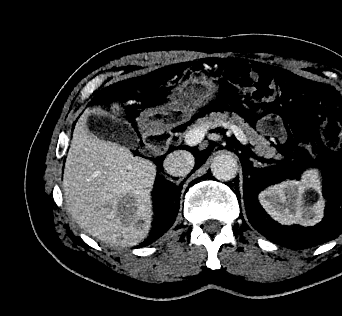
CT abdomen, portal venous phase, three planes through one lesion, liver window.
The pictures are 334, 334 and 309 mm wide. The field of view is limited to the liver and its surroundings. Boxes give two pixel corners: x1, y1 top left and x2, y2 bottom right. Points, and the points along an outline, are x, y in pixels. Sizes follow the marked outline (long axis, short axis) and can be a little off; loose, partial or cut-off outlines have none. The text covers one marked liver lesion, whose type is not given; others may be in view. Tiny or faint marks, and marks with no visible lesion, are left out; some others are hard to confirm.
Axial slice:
A hypoattenuating mass lesion is seen in the right liver lobe; it measures about 43 x 30 mm overall on this slice. It is hypoattenuating to the liver parenchyma by about 25 HU (65 versus 90 HU). It may consist of adjoining lesions. Its outline runs through 126,193 133,195 136,199 136,217 144,221 141,227 137,227 133,222 127,225 123,224 116,217 113,208 108,209 104,207 104,205 108,202 114,205 117,199 121,195.
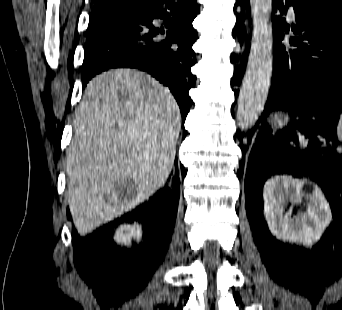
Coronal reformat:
37 x 27 mm overall. Its edge follows 124,175 130,175 135,181 137,190 136,199 130,202 129,205 118,205 117,202 114,202 113,205 107,205 103,199 104,194 113,194 114,181 116,181 117,178 123,178.
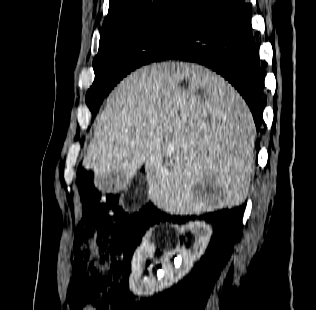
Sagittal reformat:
33 x 28 mm. Its edge follows 204,175 209,175 210,178 214,178 216,183 219,184 220,187 222,187 225,196 222,202 219,202 218,205 205,205 204,202 198,202 197,199 194,199 194,184 197,183 199,178 203,178.
Impression: The lesion spans 41 mm transverse, 35 mm anteroposterior and 30 mm craniocaudal, volume about 12 mL.